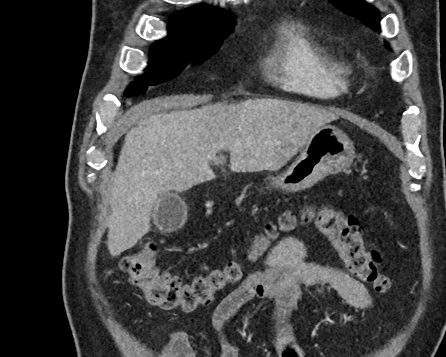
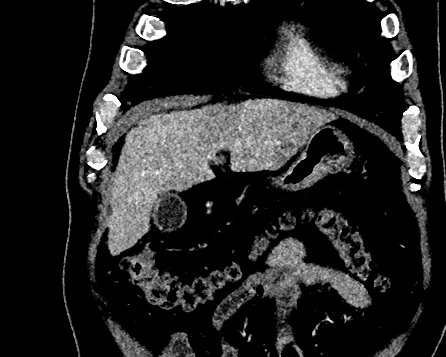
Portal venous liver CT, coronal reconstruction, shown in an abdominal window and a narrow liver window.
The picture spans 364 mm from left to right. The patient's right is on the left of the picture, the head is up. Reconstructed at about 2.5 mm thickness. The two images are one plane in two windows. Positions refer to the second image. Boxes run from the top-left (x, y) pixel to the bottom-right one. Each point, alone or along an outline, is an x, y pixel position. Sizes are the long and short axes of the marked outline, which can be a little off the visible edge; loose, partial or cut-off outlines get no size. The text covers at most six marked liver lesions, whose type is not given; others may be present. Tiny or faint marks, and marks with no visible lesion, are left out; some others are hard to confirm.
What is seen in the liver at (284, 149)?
Hypoattenuating lesion in the left liver lobe, abutting the liver capsule. It measures about 60 HU against about 80 HU in the liver around it.
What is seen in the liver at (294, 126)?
Hypoattenuating focal lesion in the left lobe, about 5 mm.